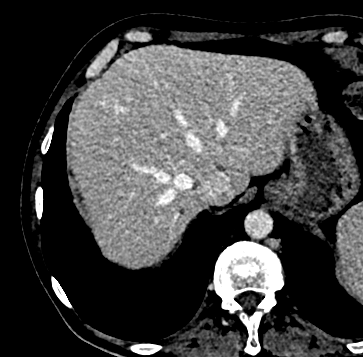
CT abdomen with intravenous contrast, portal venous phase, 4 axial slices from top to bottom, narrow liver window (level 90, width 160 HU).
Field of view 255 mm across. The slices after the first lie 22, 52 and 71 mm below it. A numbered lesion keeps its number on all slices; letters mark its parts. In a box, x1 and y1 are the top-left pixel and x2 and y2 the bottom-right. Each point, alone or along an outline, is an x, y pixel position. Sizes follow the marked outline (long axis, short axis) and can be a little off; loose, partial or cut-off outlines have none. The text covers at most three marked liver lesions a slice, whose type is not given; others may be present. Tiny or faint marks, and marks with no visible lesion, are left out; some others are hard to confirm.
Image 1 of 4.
(1) This slice shows a hypoattenuating lesion in the right liver lobe, about 4 mm. At this size it is too small to characterize. Location on the image: x1=180 y1=210 x2=183 y2=214.
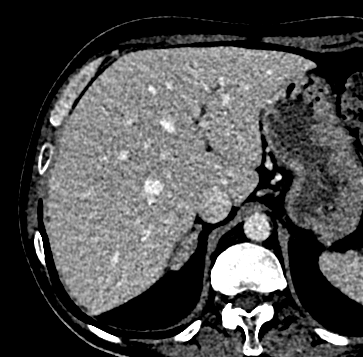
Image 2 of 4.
No focal liver lesion is marked on this slice. The liver measures about 100 HU.
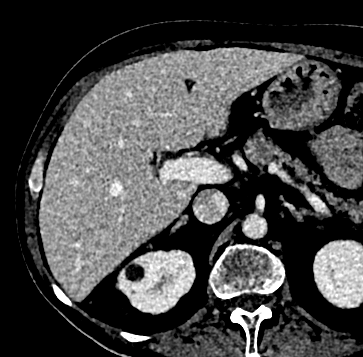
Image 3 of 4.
No focal liver lesion is marked on this slice. The liver measures about 105 HU.
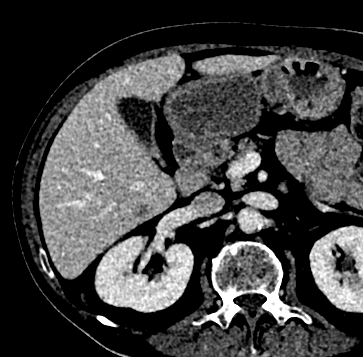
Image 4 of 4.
(2) There is a hypoattenuating lesion in the right lobe, measuring about 12 x 10 mm. It measures about 70 HU against about 105 HU in the liver around it. Position: x1=132 y1=204 x2=148 y2=217.
Conclusion: Two liver lesions are marked in the scan in the right lobe.